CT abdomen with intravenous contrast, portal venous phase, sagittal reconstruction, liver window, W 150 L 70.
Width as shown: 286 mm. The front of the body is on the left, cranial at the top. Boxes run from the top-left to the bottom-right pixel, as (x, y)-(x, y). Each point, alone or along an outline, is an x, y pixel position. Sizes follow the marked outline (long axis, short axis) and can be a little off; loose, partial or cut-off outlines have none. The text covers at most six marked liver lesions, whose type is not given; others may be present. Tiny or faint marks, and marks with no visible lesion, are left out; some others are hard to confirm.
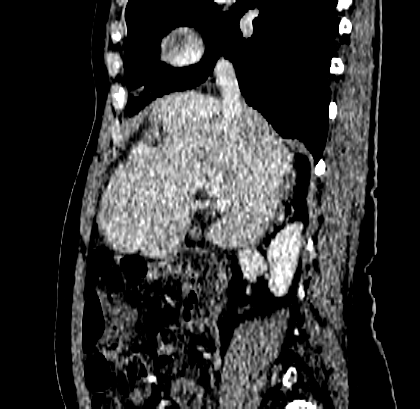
On this image: A hypoattenuating lesion is seen in the liver. Location on the image: (156, 136).
Summary: Hypoattenuating lesion in the liver on this plane.